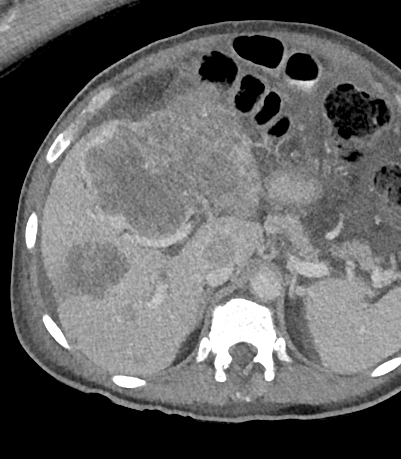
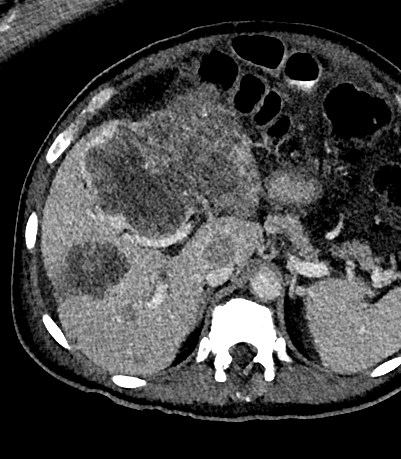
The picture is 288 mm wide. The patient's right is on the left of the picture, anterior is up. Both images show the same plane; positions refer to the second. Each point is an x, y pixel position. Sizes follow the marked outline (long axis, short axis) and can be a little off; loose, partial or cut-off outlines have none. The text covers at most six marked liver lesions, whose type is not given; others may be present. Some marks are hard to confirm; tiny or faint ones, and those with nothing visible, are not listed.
Portal venous liver CT, axial image, shown in an abdominal window and a narrow liver window.
This slice shows four marked areas, which belong to three liver lesions. (1a) Lobulated hypoattenuating, poorly enhancing part, 12.2 x 11.2 cm overall, in the liver, at (155, 173). (2) 5.6 x 4.2 cm poorly enhancing, hypoattenuating lesion in the right liver lobe, at (91, 268). (1b) Rounded hypoattenuating part, 2.4 x 2.0 cm, in the liver, at (220, 251). (3) Hypoattenuating lesion, in the right lobe, posteriorly, at (128, 312). This slice passes near its upper end. Part 1a measures about 60 HU against about 100 HU in the liver around it. It could be a cluster of lesions or two adjacent lesions that have merged.